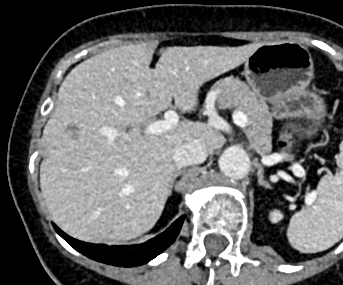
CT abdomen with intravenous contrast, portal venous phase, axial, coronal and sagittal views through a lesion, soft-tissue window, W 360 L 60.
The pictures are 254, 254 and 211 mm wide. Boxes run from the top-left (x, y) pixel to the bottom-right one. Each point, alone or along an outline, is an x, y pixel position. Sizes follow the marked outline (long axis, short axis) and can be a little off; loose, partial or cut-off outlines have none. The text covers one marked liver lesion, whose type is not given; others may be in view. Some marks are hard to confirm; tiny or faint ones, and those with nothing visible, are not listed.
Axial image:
This slice shows a hypoattenuating lesion in the right lobe, about 12 by 10 mm. It measures about 80 HU against about 125 HU in the liver around it. Position: (65, 124) to (78, 138).
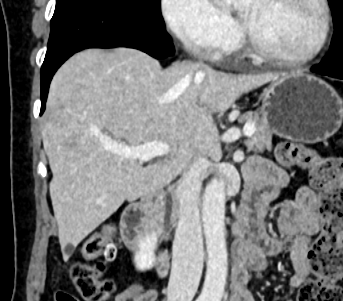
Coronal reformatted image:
11 by 9 mm. Location on the image: (65, 136) to (78, 148).
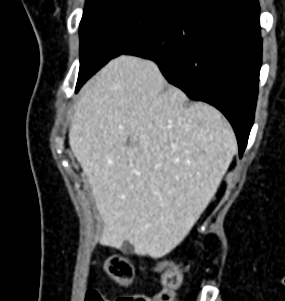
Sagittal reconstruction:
Position: (130, 142).
Impression: Hypoattenuating lesion in the right lobe.